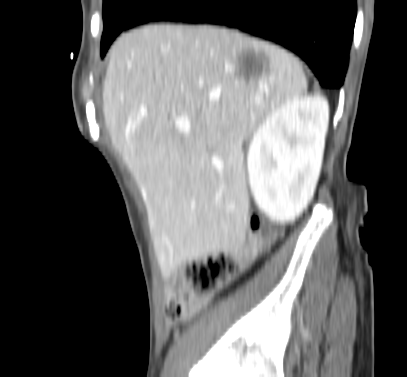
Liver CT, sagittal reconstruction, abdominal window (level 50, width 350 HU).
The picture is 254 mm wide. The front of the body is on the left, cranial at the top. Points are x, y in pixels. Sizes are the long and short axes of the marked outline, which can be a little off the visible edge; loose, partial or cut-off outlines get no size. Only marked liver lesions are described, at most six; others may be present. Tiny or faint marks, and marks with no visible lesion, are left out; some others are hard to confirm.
On this image: A hypoattenuating lesion is seen in the right liver lobe, toward the back; it measures about 24 x 21 mm on this plane. Its attenuation is about 60 HU; the adjacent liver is about 135 HU. Its attenuation is heterogeneous, from about 30 to 85 HU.
IMPRESSION: Hypoattenuating lesion in the right liver lobe, up to 2.4 cm here.